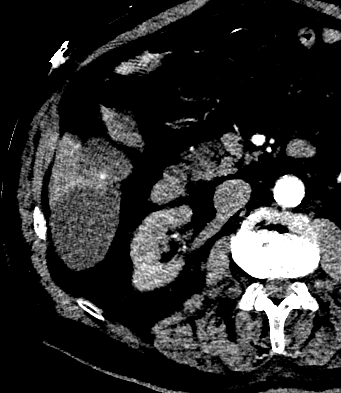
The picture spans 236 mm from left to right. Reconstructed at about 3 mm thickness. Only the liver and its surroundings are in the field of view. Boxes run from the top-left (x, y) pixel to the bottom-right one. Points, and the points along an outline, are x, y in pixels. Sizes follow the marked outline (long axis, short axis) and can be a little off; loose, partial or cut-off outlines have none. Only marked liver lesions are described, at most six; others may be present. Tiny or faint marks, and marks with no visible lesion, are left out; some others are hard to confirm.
Liver CT, transverse slice, liver window.
Findings: A hypoattenuating lesion is seen in the right hepatic lobe. Its attenuation is about 10 HU; the adjacent liver is about 45 HU. Position: (83, 234).
Conclusion: Hypoattenuating lesion in the right hepatic lobe on this slice.